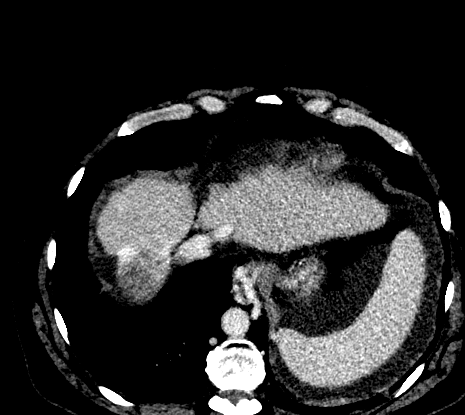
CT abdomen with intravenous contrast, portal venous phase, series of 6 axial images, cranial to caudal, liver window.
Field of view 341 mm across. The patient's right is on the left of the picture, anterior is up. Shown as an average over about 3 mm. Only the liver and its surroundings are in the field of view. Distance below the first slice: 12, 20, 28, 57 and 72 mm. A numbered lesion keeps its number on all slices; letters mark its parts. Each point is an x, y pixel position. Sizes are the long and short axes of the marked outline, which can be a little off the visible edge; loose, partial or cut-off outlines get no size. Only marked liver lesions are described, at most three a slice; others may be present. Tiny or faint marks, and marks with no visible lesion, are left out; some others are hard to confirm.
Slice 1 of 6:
(1) This slice shows a hypoattenuating lesion mainly in the right lobe, about 4.0 x 3.2 cm. Its attenuation is about 70 HU; the adjacent liver is about 105 HU.
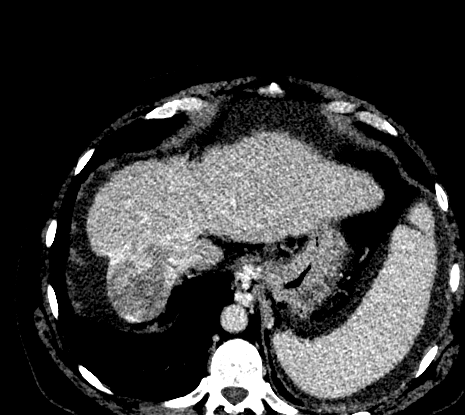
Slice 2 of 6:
(1) Ovoid hypoattenuating mass lesion mainly in the right lobe, abutting the liver capsule, about 5.8 x 4.4 cm. It measures about 80 HU against about 115 HU in the liver around it.
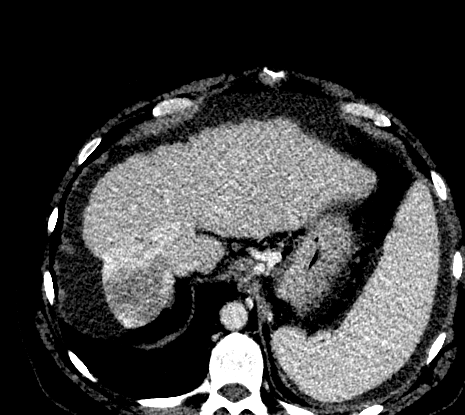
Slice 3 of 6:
(1) A hypoattenuating lesion is seen mainly in the right lobe, subcapsular; it measures about 5.8 x 4.5 cm on this slice. It is hypoattenuating to the liver parenchyma by about 25 HU (85 versus 110 HU).
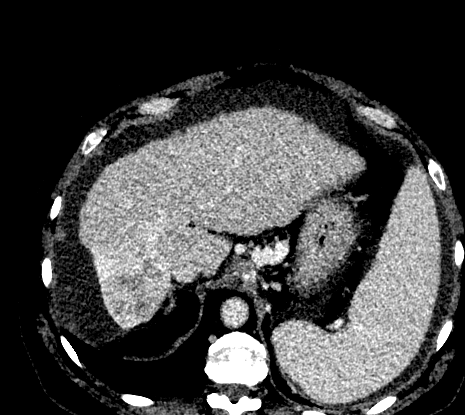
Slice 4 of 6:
(1) There is a round hypoattenuating lesion in the right lobe, posteriorly, measuring about 4.8 x 4.0 cm. It measures about 100 HU against about 120 HU in the liver around it.
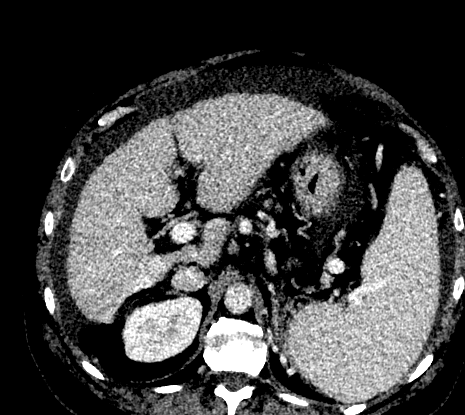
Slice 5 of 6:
No focal liver lesion is marked on this slice. The liver measures about 105 HU.
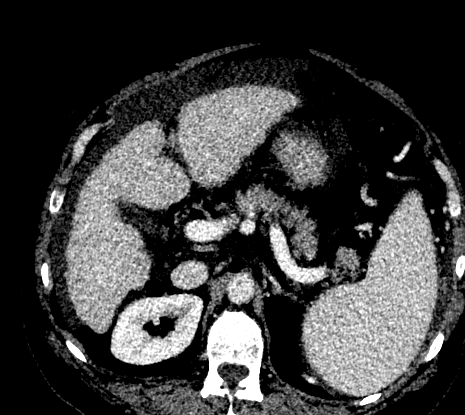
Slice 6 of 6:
No focal liver lesion is marked on this slice. The liver measures about 105 HU.
Conclusion: One marked liver lesion is seen on these slices in the right lobe. It spans 48 mm transverse, 60 mm anteroposterior and 54 mm craniocaudal, volume about 56 mL.